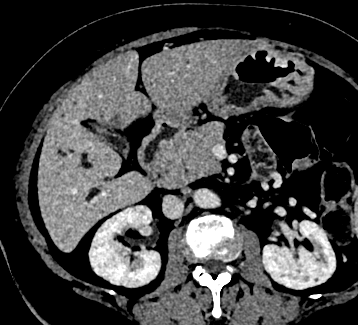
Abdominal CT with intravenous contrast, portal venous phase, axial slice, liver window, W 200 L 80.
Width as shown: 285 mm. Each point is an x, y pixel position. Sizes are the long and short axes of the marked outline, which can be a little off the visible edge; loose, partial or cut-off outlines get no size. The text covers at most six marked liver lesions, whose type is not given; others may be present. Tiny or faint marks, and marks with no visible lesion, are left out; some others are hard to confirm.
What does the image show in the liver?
A rounded poorly enhancing, hypoattenuating lesion is seen in the right lobe; it measures about 10 x 10 mm on this slice.
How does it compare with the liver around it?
Its attenuation is about 50 HU; the adjacent liver is about 85 HU.
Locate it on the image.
It lies at (116, 119).